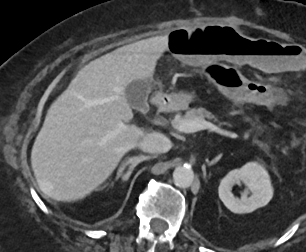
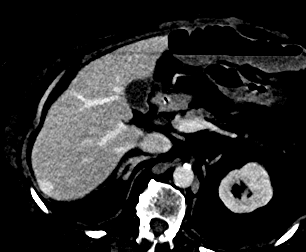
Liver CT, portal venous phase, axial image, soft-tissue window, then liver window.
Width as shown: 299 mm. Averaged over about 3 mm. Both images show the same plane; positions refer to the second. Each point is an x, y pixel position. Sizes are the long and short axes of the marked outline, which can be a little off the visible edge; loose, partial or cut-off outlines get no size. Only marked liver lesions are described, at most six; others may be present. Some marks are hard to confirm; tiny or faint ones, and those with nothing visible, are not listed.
This slice shows a hyperattenuating focal lesion in the right liver lobe, posteriorly, about 17 by 11 mm. Its attenuation is about 135 HU; the adjacent liver is about 100 HU.